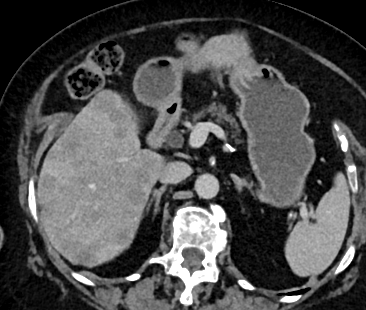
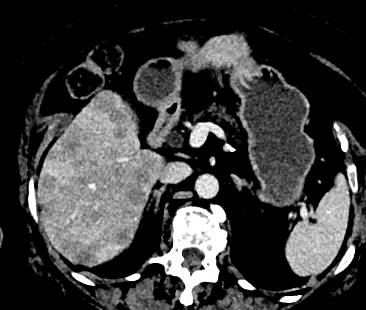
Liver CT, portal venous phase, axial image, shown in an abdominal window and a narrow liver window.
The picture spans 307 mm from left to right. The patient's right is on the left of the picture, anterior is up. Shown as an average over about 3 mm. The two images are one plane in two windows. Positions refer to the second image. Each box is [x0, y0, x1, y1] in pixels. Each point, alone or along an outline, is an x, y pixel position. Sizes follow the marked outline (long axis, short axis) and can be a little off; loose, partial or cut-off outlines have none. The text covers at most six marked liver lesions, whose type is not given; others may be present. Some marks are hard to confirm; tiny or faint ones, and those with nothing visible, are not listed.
{"findings": "This slice shows at least five marked areas, which belong to at least two liver lesions. (1a) Lobulated mildly hypoattenuating part in the liver, at (137, 195). This slice passes near its lower end. (1b) Lobulated hypoattenuating part, in the liver, at (105, 103). This slice passes near its lower end. (1c) Hypoattenuating part in the right lobe, toward the back, subcapsular, at (79, 253). This slice passes near its lower end. (1d) Hypoattenuating part, in the right lobe, posteriorly, subcapsular, at (123, 236). This slice passes near its lower end. (2) Hypoattenuating lesion, in the right liver lobe, at (72, 144).", "appearance": "Part 1a measures about 70 HU against about 85 HU in the liver around it. It could be a cluster of lesions or two adjacent lesions that have merged.", "impression": "Multiple liver lesions. All are hypoattenuating to the liver."}